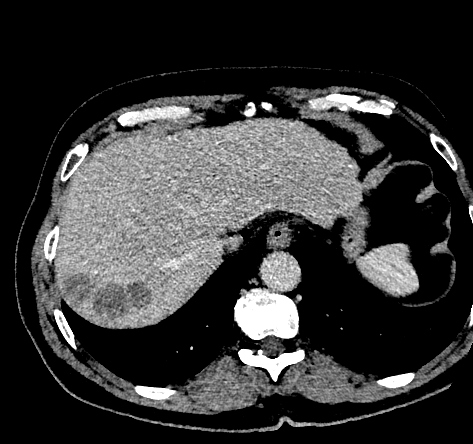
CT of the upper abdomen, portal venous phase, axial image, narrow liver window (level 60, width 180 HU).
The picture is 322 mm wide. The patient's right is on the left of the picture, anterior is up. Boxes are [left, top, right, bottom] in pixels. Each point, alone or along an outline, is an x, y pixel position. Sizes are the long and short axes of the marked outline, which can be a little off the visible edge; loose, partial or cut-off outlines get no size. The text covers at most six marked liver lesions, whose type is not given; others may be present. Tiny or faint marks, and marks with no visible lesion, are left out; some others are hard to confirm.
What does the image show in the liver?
There is a lobulated poorly enhancing, hypoattenuating lesion in the right liver lobe, measuring about 61 by 26 mm overall.
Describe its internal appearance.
It measures about 50 HU against about 85 HU in the liver around it. Its outline is notched, as when neighboring lesions touch.
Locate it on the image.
Position: [63, 274, 150, 320].